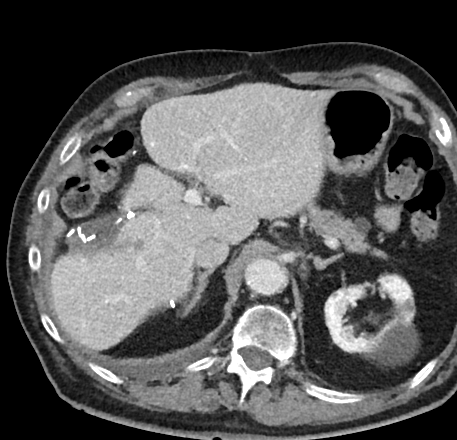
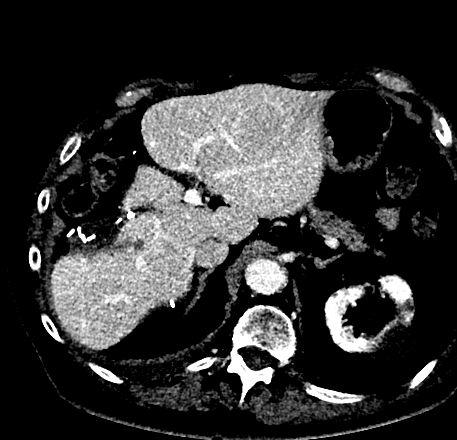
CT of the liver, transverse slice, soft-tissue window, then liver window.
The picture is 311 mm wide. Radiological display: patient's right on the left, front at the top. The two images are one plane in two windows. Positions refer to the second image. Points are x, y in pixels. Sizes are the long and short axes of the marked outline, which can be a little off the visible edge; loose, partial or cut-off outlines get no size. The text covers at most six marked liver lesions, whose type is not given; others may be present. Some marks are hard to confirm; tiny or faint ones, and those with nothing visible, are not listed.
Findings: There is a hypoattenuating lesion in the right lobe. This slice passes near its lower end. Its attenuation is about 80 HU; the adjacent liver is about 130 HU. Location on the image: (138, 245).
Summary: Hypoattenuating lesion in the right lobe on this slice.